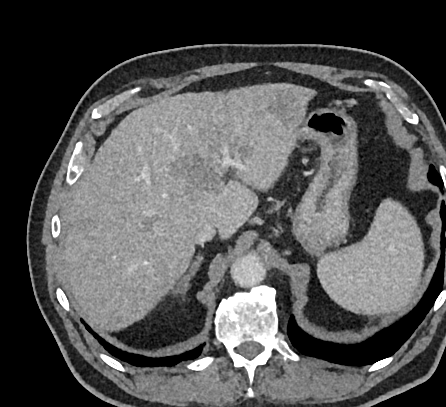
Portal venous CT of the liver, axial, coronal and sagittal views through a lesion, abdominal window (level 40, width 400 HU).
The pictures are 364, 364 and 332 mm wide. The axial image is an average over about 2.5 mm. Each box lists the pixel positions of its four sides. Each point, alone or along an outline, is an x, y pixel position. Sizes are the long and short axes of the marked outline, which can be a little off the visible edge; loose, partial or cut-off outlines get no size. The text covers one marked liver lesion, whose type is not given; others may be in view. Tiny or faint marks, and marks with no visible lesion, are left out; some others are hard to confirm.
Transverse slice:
A hypoattenuating lesion is seen in the left hepatic lobe; it measures about 28 x 27 mm on this slice. Its attenuation is about 55 HU; the adjacent liver is about 80 HU. Position: left=267, top=91, right=300, bottom=124.
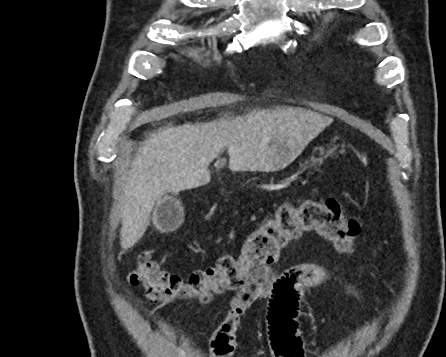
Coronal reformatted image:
Position: (284, 145).
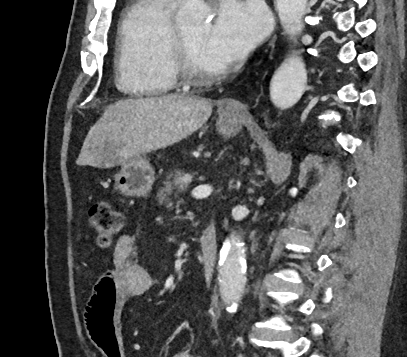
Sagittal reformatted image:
It lies at (107, 147).
Impression: Hypoattenuating lesion in the left hepatic lobe.